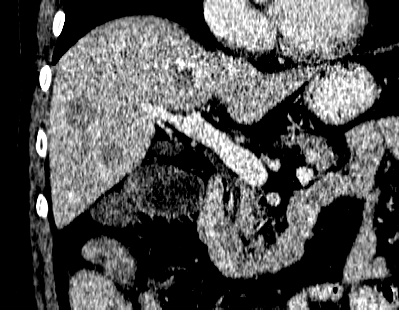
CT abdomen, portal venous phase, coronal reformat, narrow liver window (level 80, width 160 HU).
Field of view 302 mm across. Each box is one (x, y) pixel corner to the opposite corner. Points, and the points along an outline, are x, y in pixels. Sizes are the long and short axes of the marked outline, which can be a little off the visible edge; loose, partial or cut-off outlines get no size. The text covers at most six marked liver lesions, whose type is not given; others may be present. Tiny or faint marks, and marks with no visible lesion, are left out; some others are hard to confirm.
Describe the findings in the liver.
This plane shows at least three marked liver lesions. (1) Rounded hypoattenuating lesion, 2.7 x 2.4 cm, in the right liver lobe, within (64, 93) to (95, 128). (2) 1.9 x 1.8 cm round hypoattenuating focal lesion in the liver, within (173, 67) to (194, 90). (3) Hypoattenuating lesion, 1.8 x 1.8 cm, in the right lobe, within (99, 145) to (121, 168).
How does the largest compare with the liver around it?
Lesion 1 measures about 75 HU against about 105 HU in the liver around it.